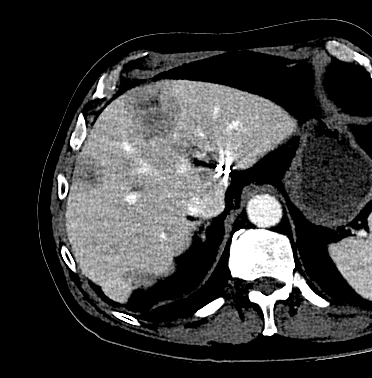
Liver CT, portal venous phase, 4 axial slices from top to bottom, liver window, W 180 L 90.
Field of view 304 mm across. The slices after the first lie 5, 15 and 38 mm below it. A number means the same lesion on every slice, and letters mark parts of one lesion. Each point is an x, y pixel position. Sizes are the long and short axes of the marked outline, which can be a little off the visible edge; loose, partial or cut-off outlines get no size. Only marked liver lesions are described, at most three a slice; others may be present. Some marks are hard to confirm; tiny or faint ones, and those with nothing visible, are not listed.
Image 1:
This slice shows at least three marked liver lesions. (1) Hypoattenuating lesion, 47 x 45 mm, mostly in the right hepatic lobe, at (154, 112). (2) 28 x 25 mm round hypoattenuating lesion in the right liver lobe, at (89, 174). (3) Hypoattenuating lesion, 25 x 13 mm, in the right liver lobe, posteriorly, at (135, 277). Lesion 1 is hypoattenuating to the liver parenchyma by about 25 HU (85 versus 110 HU).
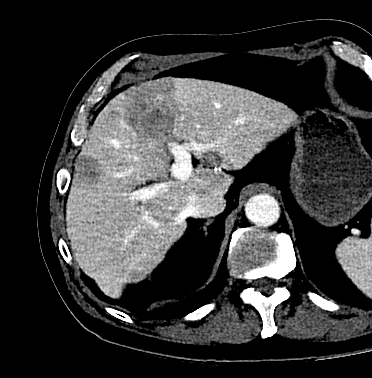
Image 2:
At least four marked liver lesions are seen on this slice. (1) 51 x 45 mm round hypoattenuating mass in the liver, at (150, 108). (2) 26 x 23 mm round hypoattenuating lesion in the right hepatic lobe, at (88, 171). (4) 14 x 11 mm hypoattenuating lesion in the liver, at (211, 158). Lesion 1's attenuation is about 90 HU; the adjacent liver is about 115 HU.
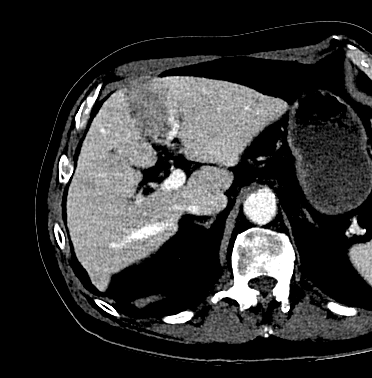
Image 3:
(1) There is a hypoattenuating mass lesion mostly in the right hepatic lobe, measuring about 53 x 32 mm. Its attenuation is about 85 HU; the adjacent liver is about 115 HU.
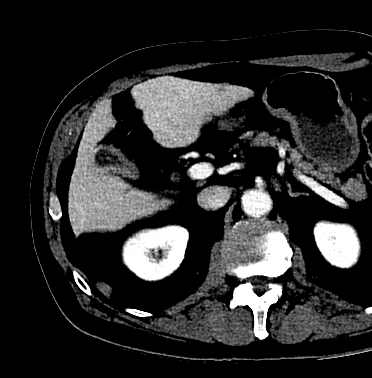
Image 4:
(5) A hypoattenuating lesion is seen in the left hepatic lobe, subcapsular. Position: (221, 87).
Conclusion: Five marked liver lesions are seen on these slices in both lobes. The largest spans 46 mm transverse, 54 mm anteroposterior and 42 mm craniocaudal, volume about 42 mL.